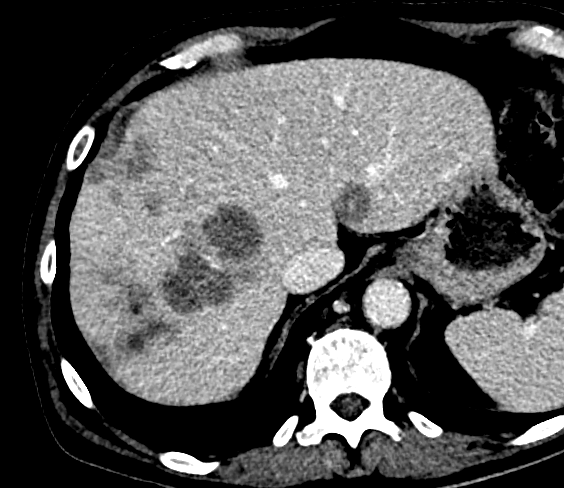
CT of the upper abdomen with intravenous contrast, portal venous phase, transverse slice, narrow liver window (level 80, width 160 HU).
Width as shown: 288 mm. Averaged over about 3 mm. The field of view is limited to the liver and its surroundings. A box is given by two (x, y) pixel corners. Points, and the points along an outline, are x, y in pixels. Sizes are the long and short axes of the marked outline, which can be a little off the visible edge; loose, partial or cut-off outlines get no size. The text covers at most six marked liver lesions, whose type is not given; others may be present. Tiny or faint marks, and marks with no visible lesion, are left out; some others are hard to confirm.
FINDINGS: There are at least five marked areas on this slice; they are parts of at least three liver lesions. (1a) Hypoattenuating, poorly enhancing part, 6.4 x 3.6 cm, mainly in the right lobe, within (161, 204)-(263, 313). (1b) Hypoattenuating part, 3.8 x 2.2 cm overall, in the right liver lobe, posteriorly, outline (124, 283) (138, 283) (145, 287) (149, 293) (149, 314) (170, 324) (173, 331) (168, 336) (154, 340) (145, 351) (133, 356) (126, 356) (117, 347) (120, 337) (133, 324) (133, 319) (127, 313) (122, 301) (121, 285). (2a) Lobulated hypoattenuating part, in the right lobe, toward the front, subcapsular, at (138, 161). It is larger on the slices below. (3) Rounded hypoattenuating lesion, 2.2 x 1.9 cm, in the liver, within (333, 183)-(372, 224). (2b) Hypoattenuating part in the right liver lobe, at (152, 204). This slice passes near its upper end. Part 1a is hypoattenuating to the liver parenchyma by about 50 HU (55 versus 105 HU).
Impression: Multiple liver lesions. All are hypoattenuating to the liver.